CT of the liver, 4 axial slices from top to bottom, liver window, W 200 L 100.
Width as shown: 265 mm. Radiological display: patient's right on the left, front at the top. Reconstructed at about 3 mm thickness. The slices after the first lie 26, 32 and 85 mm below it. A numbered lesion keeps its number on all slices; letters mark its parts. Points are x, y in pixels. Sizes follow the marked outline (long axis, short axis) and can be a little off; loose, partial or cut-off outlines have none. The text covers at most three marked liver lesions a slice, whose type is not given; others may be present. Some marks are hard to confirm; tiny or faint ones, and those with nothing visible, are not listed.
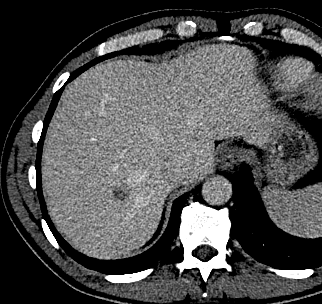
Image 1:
(1) This slice shows an ovoid hypoattenuating focal lesion in the right liver lobe, about 1.3 x 1.0 cm. It measures about 65 HU against about 110 HU in the liver around it. Location on the image: (118, 193).
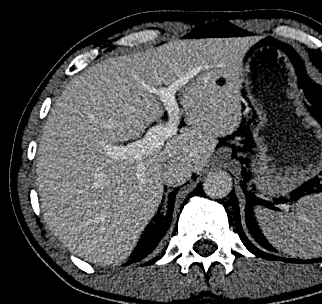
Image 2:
(2) Hypoattenuating lesion in the left hepatic lobe, about 0.9 cm. It lies at (221, 81).
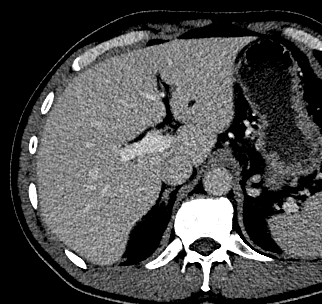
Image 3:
(3) This slice shows a hypoattenuating focal lesion in the left lobe, about 0.7 x 0.5 cm. It is too small to characterize. Location on the image: (191, 102).
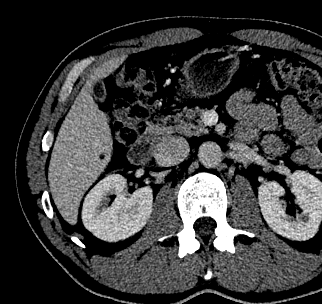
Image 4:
(4) Hypoattenuating lesion in the right hepatic lobe, about 0.6 cm. It is too small to characterize. Location on the image: (102, 156).
Summary: These slices show four marked liver lesions in both lobes. The largest is 1.4 x 1.1 x 0.9 cm in extent (transverse x anteroposterior x craniocaudal), about 0.57 mL.